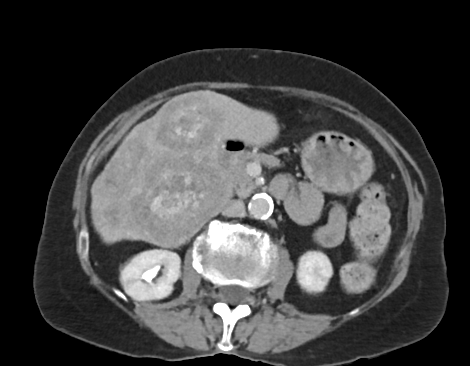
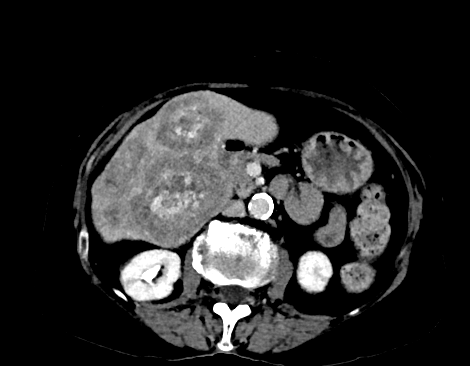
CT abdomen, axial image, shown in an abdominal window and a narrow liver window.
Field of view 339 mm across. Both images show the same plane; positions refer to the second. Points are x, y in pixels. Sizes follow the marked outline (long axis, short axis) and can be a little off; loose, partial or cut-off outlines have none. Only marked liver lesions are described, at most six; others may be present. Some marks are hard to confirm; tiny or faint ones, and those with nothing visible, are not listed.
{"findings": "A lobulated slightly hypoattenuating lesion is seen in the liver; it measures about 116 by 83 mm overall on this slice.", "appearance": "Its attenuation is about 80 HU; the adjacent liver is about 95 HU. Its attenuation is heterogeneous, from about 65 to 115 HU. It may consist of adjoining lesions.", "impression": "Lobulated slightly hypoattenuating lesion in the liver, 11.6 cm on this slice."}